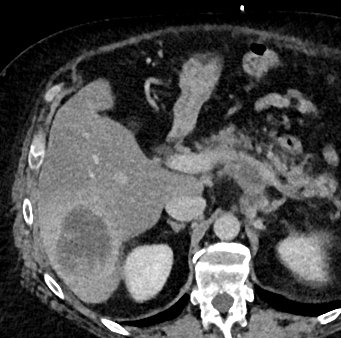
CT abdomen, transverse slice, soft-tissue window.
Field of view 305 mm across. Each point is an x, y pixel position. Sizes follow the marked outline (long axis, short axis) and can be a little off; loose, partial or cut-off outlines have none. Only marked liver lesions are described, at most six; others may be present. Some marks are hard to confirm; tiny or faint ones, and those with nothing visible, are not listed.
There is a hypoattenuating lesion in the right lobe, posteriorly. It is hypoattenuating to the liver parenchyma by about 50 HU (30 versus 80 HU). It lies at (85, 237).